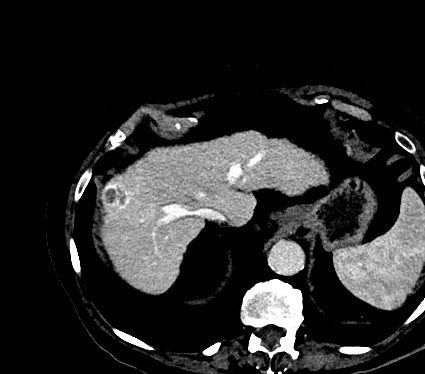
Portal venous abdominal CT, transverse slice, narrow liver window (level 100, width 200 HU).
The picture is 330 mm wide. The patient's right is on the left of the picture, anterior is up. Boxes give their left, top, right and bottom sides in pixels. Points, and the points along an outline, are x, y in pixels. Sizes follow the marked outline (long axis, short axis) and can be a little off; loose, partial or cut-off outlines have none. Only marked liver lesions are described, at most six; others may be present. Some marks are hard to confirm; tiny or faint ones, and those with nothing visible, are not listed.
On this image: This slice shows a hypoattenuating focal lesion in the right liver lobe, about 17 x 13 mm. It is hypoattenuating to the liver parenchyma by about 45 HU (90 versus 135 HU). Its edge follows (111, 188) (118, 188) (124, 193) (125, 200) (122, 204) (109, 203) (105, 200) (105, 192).
IMPRESSION: Hypoattenuating focal lesion, 1.7 cm, in the right liver lobe.